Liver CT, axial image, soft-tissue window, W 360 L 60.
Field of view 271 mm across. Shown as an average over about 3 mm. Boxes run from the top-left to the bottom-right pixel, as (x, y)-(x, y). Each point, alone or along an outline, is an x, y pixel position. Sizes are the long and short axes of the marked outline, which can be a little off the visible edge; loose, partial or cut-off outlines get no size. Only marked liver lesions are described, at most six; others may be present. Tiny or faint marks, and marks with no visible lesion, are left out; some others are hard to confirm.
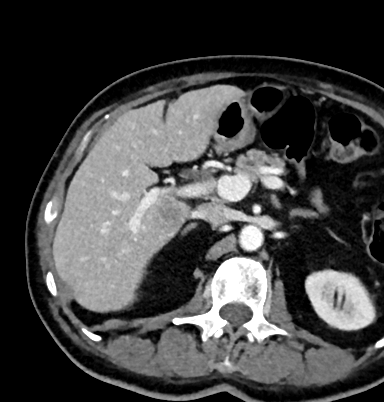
A rounded hypoattenuating focal lesion is seen mostly in the right hepatic lobe; it measures about 2.2 x 2.1 cm on this slice. It measures about 85 HU against about 120 HU in the liver around it. Its outline runs through (167, 198) (177, 202) (183, 209) (183, 218) (181, 222) (174, 228) (159, 227) (154, 220) (154, 213) (157, 205) (163, 199).